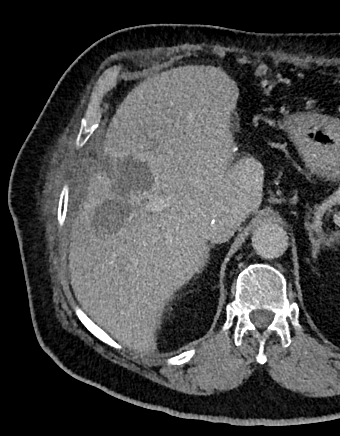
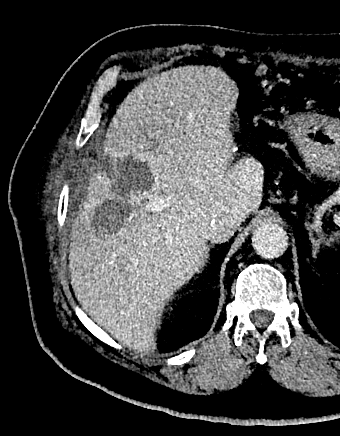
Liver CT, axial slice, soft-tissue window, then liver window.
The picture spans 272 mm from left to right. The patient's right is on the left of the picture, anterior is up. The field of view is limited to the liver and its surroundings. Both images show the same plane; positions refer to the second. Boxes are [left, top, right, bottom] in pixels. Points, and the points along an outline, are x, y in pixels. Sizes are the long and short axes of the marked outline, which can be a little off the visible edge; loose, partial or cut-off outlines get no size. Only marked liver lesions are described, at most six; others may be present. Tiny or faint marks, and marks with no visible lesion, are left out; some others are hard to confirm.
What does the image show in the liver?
A hypoattenuating lesion is seen in the right lobe; it measures about 70 by 47 mm overall on this slice.
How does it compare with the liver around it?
It measures about 25 HU against about 65 HU in the liver around it. Its outline is notched, as when neighboring lesions touch.
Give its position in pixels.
Its bounding box is [90, 155, 153, 234].